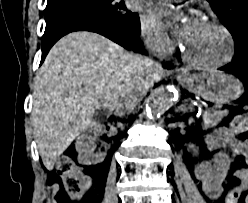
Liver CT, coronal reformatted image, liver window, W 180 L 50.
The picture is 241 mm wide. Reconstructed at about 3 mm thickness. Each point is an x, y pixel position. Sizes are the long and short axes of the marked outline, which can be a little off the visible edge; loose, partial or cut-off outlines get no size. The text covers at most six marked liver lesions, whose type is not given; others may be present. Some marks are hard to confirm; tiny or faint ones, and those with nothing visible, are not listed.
Hypoattenuating lesion in the right liver lobe, subcapsular, about 19 by 15 mm. It measures about 0 HU against about 60 HU in the liver around it. It is well defined.